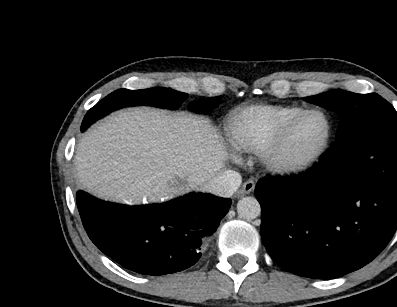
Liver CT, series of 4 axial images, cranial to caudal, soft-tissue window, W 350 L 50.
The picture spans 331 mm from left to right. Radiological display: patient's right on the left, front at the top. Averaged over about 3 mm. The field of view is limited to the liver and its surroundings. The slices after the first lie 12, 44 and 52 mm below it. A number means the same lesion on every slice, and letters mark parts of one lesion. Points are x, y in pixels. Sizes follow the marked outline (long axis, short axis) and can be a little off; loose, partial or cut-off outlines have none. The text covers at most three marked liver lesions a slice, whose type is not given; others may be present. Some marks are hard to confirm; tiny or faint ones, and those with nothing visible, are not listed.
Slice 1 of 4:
(1) There is a hypoattenuating lesion in the right hepatic lobe, measuring about 1.8 x 1.4 cm. Its attenuation is about 55 HU; the adjacent liver is about 95 HU.
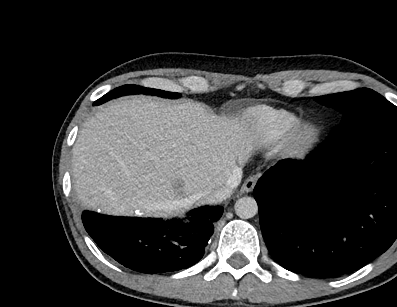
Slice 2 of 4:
(1) Oval hypoattenuating lesion in the right hepatic lobe, about 1.5 x 1.0 cm. It is hypoattenuating to the liver parenchyma by about 40 HU (60 versus 100 HU).
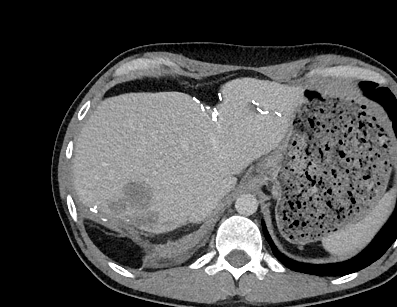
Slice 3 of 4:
One marked liver lesion appears as two separate parts on this slice. (2a) 3.9 x 2.8 cm hypoattenuating part in the right lobe, posteriorly, at (136, 195). (2b) 2.0 x 1.2 cm oval hypoattenuating part in the right liver lobe, toward the back, at (149, 219). Part 2a is hypoattenuating to the liver parenchyma by about 40 HU (50 versus 90 HU).
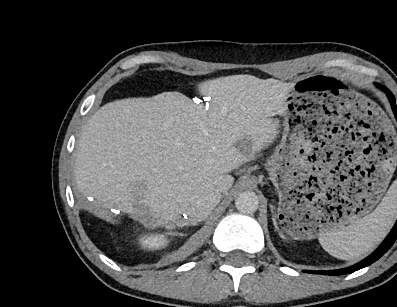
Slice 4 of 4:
There are three marked areas on this slice; they are parts of two liver lesions. (3) 1.8 x 1.7 cm hypoattenuating focal lesion in the liver, at (245, 145). (2a) Hypoattenuating part, in the right lobe, posteriorly, at (138, 189). This slice passes near its lower end. (2b) Hypoattenuating part in the right liver lobe, toward the back, at (149, 219). It is larger on the slices above. Lesion 3 measures about 55 HU against about 100 HU in the liver around it.
Summary: These slices show three marked liver lesions.